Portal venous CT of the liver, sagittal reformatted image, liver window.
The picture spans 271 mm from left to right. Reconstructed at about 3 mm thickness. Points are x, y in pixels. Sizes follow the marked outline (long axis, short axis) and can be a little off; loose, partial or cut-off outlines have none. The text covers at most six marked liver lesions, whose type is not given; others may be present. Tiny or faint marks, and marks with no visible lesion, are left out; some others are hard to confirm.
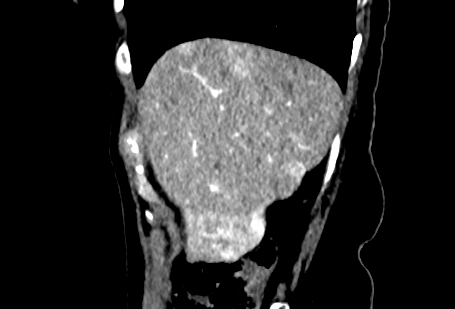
- Findings: This plane shows two marked liver lesions. (1) Hyperattenuating lesion, in the right liver lobe, at (211, 228). This plane passes near its edge. (2) Hyperattenuating lesion, in the right lobe, at (240, 62).
- Impression: Two liver lesions in the right lobe on this plane.